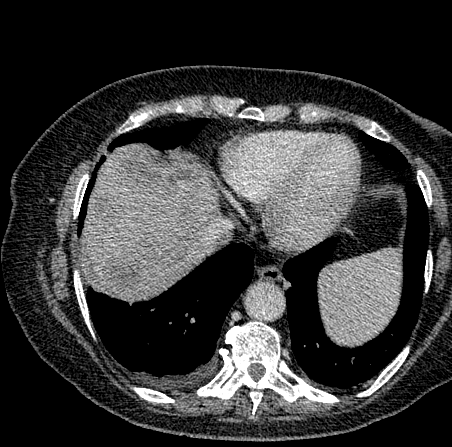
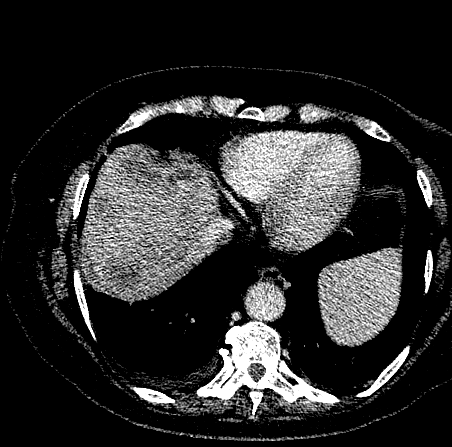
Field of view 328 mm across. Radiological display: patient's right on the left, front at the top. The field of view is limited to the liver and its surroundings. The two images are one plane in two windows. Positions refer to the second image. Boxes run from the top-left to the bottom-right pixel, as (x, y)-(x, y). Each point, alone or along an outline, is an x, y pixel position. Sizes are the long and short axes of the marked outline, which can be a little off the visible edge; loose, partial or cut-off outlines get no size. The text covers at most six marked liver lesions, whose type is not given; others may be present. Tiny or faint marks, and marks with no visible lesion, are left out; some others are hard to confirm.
Abdominal CT, portal venous phase, axial slice, shown in an abdominal window and a narrow liver window.
This slice shows at least three marked liver lesions. (1) Hypoattenuating mass lesion, in the liver, at (162, 173). (2) 27 by 25 mm round hypoattenuating focal lesion in the right hepatic lobe, outline (114, 258) (127, 258) (135, 260) (138, 263) (140, 268) (139, 276) (137, 282) (133, 287) (122, 290) (112, 285) (106, 279) (104, 267) (110, 259). (3) Hypoattenuating lesion in the right liver lobe, at (103, 208). Lesion 1 measures about 55 HU against about 85 HU in the liver around it.